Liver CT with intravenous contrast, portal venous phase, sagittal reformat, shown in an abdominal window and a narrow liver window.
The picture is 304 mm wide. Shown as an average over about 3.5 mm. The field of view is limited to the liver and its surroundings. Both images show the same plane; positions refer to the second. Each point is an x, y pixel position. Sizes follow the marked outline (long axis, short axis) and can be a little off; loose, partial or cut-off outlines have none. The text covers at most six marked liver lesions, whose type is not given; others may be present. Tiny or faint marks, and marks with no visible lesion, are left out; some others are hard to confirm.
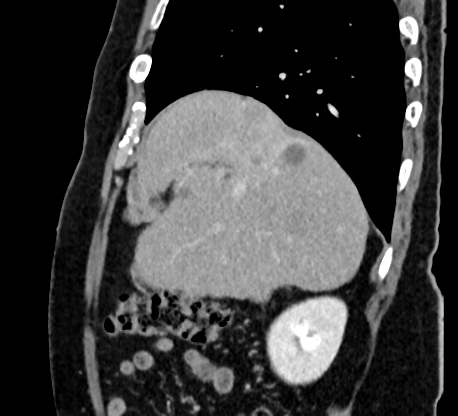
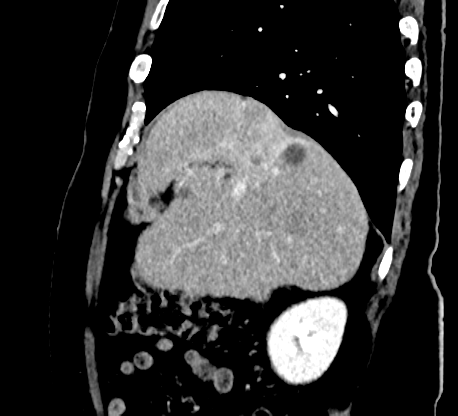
On this image: This plane shows three marked liver lesions. (1) Round hypoattenuating, poorly enhancing lesion, 15 x 13 mm, in the right liver lobe, toward the back, at (294, 154). (2) Hypoattenuating lesion in the right liver lobe, at (185, 192). This plane passes near its edge. (3) 5 mm hypoattenuating focal lesion in the right liver lobe, at (255, 161). At this size, lesion 3 is too small to characterize. Lesion 1 is hypoattenuating to the liver parenchyma by about 55 HU (45 versus 100 HU). Its margin is well defined.
Conclusion: Three liver lesions in the right lobe, the largest 1.5 cm on this plane. All are hypoattenuating to the liver.